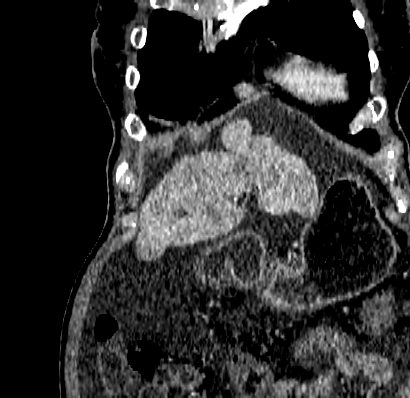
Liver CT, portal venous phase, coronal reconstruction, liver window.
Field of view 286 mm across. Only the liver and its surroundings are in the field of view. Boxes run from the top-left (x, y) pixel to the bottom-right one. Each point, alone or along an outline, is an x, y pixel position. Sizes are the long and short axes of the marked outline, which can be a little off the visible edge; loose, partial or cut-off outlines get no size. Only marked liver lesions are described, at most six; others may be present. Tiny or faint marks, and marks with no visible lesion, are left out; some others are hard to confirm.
FINDINGS: This plane shows at least two marked liver lesions. (1) Heterogeneously enhancing lesion, in the left lobe, at (238, 168). (2) 0.9 x 0.7 cm hypoattenuating focal lesion in the liver, outline 177,209 185,209 186,214 184,217 174,217 174,212 176,212. Lesion 1's values run from about 55 to 115 HU. It could be a cluster of lesions or two adjacent lesions that have merged.
Summary: Multiple liver lesions.